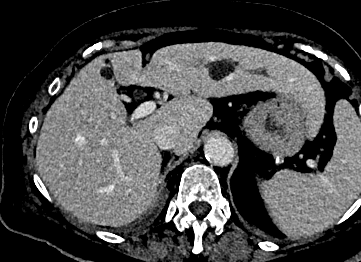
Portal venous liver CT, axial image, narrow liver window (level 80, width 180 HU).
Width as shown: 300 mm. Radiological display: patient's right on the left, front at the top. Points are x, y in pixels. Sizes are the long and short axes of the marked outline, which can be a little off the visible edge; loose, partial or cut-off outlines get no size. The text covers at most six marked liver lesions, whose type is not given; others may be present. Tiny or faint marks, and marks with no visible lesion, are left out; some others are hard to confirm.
This slice shows three marked liver lesions. (1) Ovoid hypoattenuating focal lesion, 22 by 16 mm, in the left liver lobe, at (218, 70). (2) Rounded hypoattenuating lesion, 12 by 11 mm, in the liver, at (107, 72). (3) Hypoattenuating lesion, 5 mm, in the liver, at (107, 61). Lesion 3 is too small to characterize. Lesion 1's attenuation is about 10 HU; the adjacent liver is about 95 HU. It is well defined.